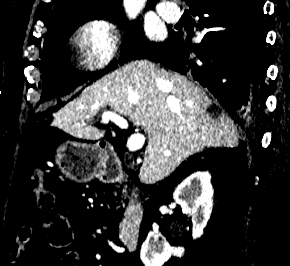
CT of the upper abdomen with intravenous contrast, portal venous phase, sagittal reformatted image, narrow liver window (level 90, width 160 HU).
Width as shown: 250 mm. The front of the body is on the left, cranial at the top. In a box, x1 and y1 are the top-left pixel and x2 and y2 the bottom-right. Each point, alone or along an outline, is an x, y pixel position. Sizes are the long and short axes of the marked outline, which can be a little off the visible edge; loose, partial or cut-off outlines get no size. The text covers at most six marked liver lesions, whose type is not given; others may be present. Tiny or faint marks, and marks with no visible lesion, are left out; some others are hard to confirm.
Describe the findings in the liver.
A hypoattenuating lesion is seen in the right hepatic lobe, posteriorly, abutting the liver capsule; it measures about 14 x 13 mm on this plane.
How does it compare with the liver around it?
It measures about 15 HU against about 105 HU in the liver around it. It is well circumscribed.
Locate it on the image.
Position: x1=207 y1=103 x2=221 y2=118.